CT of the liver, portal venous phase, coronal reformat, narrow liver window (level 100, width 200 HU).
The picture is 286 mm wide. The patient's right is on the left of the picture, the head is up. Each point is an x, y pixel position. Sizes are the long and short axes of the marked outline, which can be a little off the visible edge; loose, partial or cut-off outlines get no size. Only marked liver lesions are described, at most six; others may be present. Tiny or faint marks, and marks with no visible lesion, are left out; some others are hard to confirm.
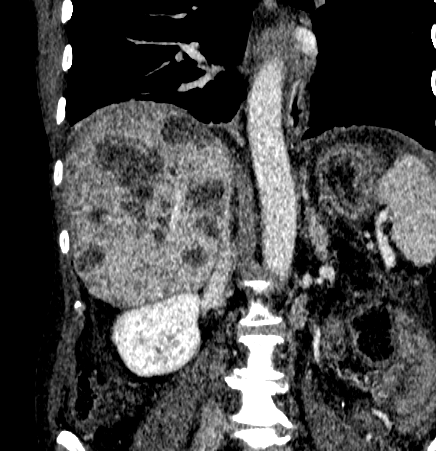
On this image: This plane shows at least eight marked areas, which belong to at least three liver lesions. (1a) Lobulated hypoattenuating part, 6.6 x 4.0 cm overall, in the right liver lobe, at (138, 168). (1b) Hypoattenuating part, 4.0 x 2.8 cm, in the liver, at (207, 199). (1c) Oval poorly enhancing, hypoattenuating part, 3.2 x 2.1 cm, mainly in the right lobe, abutting the liver capsule, at (176, 129). (2) Hypoattenuating, poorly enhancing focal lesion, 2.1 x 1.7 cm, in the right liver lobe, at (91, 256). (1d) 1.5 x 1.3 cm rounded poorly enhancing, hypoattenuating part in the liver, at (197, 256). (3) 1.2 x 1.1 cm rounded hypoattenuating focal lesion in the right liver lobe, at (97, 213). Part 1a is hypoattenuating to the liver parenchyma by about 50 HU (55 versus 105 HU). It is partially enhancing, ranging from about 30 to 90 HU. Its outline is notched, as when neighboring lesions touch.
Impression: Multiple liver lesions, up to 6.6 cm here. All are hypoattenuating to the liver.